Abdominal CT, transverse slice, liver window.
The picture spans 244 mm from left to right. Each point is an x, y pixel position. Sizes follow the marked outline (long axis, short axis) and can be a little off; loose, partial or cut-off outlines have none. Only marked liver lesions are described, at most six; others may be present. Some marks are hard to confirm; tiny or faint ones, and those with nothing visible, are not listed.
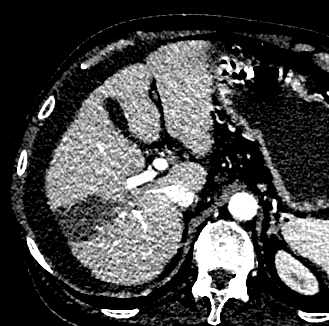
{"findings": "An oval hypoattenuating mass is seen in the right lobe; it measures about 46 by 31 mm on this slice.", "appearance": "It measures about 60 HU against about 120 HU in the liver around it. Its margin is well defined.", "impression": "Oval hypoattenuating mass in the right lobe, 4.6 cm on this slice."}